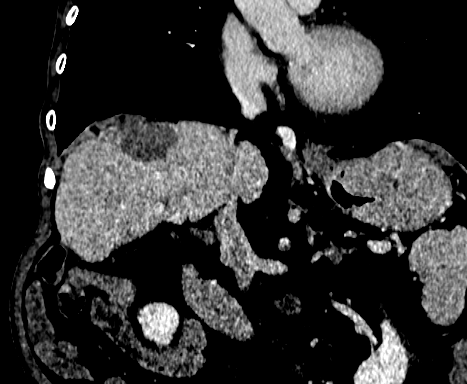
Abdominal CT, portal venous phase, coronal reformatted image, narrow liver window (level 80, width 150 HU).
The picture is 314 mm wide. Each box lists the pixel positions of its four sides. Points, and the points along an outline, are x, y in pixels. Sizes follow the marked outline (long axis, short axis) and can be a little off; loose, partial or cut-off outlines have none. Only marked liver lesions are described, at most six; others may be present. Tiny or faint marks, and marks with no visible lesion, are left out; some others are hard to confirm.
- Findings: There is an ovoid hypoattenuating, poorly enhancing lesion in the right lobe, measuring about 3.9 x 2.7 cm.
- Appearance: Its attenuation is about 50 HU; the adjacent liver is about 90 HU.
- Position: Its edge follows (142, 122) (159, 122) (160, 124) (168, 125) (175, 132) (177, 139) (169, 147) (164, 157) (159, 158) (158, 160) (142, 160) (141, 158) (137, 158) (129, 154) (122, 148) (119, 135) (131, 125) (141, 124).
- Impression: Ovoid hypoattenuating, poorly enhancing lesion in the right lobe, 3.9 cm on this plane.